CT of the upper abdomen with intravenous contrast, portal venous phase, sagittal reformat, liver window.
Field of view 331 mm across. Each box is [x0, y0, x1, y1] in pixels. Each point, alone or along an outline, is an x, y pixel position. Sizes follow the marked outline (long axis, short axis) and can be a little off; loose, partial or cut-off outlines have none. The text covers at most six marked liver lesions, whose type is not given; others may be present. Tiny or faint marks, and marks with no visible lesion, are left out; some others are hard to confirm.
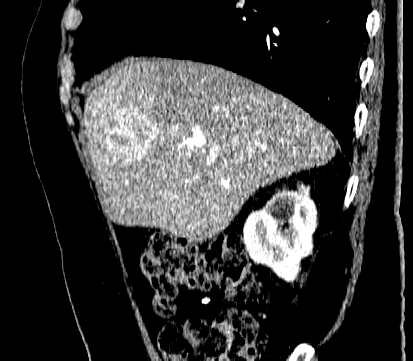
This plane shows a hyperattenuating mass in the liver. It measures about 115 HU against about 95 HU in the liver around it. It enhances unevenly, from about 80 to 145 HU. It lies at (136, 129).